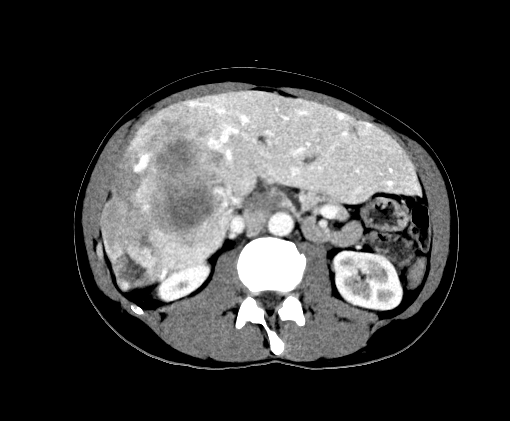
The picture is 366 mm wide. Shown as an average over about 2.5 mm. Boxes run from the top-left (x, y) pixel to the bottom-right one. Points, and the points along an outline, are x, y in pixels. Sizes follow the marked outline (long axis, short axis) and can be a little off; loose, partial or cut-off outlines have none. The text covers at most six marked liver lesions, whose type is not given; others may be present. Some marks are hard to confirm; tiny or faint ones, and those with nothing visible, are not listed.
Liver CT with intravenous contrast, portal venous phase, axial image, liver window.
{"findings": "At least three marked liver lesions are seen on this slice. (1) Large hypoattenuating mass, mostly in the right hepatic lobe, at (186, 199). It is larger on the slices above. (2) 24 by 19 mm hypoattenuating, poorly enhancing lesion in the right liver lobe, outline 125,254 138,261 145,268 145,278 141,282 131,284 123,282 119,279 117,274 117,263 119,258. (3) 10 by 10 mm hypoattenuating focal lesion in the liver, outline 216,151 221,153 223,156 222,161 217,165 210,160 211,153.", "appearance": "Lesion 1 is hypoattenuating to the liver parenchyma by about 40 HU (75 versus 115 HU).", "impression": "Multiple liver lesions. All are hypoattenuating to the liver."}